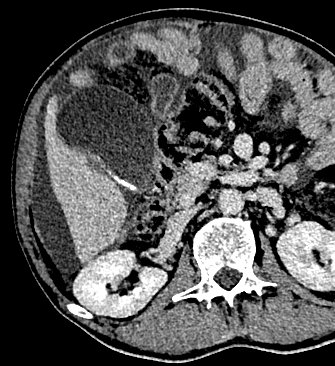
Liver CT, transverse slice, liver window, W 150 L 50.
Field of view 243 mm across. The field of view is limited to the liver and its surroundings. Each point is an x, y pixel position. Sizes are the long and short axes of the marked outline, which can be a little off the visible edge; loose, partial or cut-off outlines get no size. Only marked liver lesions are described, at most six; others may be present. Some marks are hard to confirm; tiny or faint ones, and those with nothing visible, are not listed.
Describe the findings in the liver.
A hypoattenuating focal lesion is seen in the right hepatic lobe.
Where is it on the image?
It lies at (90, 163).